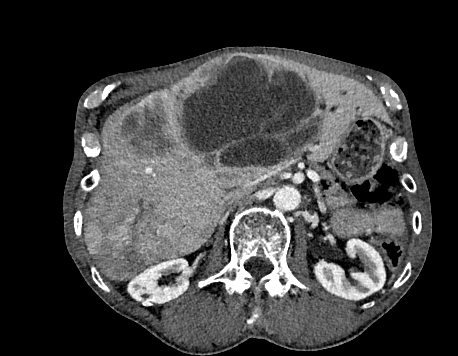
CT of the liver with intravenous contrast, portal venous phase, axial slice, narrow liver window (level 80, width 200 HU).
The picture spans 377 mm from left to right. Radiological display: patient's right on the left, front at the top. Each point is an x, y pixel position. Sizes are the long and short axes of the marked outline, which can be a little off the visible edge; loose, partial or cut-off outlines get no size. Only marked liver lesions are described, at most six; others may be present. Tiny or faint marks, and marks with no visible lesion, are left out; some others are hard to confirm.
Description: One marked liver lesion appears as at least two separate parts on this slice. (1a) 11.7 x 9.1 cm hypoattenuating part mainly in the left lobe, at (253, 111). (1b) 5.0 x 4.6 cm rounded hypoattenuating, poorly enhancing part mostly in the right hepatic lobe, at (146, 129). Part 1a is hypoattenuating to the liver parenchyma by about 65 HU (30 versus 95 HU).